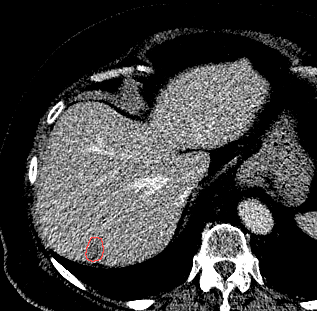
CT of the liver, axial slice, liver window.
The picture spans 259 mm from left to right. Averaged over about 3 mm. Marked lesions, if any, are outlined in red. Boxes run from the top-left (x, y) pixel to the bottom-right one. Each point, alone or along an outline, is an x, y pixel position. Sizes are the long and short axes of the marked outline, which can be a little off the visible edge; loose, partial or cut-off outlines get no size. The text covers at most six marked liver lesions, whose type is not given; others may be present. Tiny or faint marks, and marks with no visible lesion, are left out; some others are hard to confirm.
Description: This slice shows a hypoattenuating focal lesion in the right hepatic lobe, posteriorly, about 19 by 13 mm. Its attenuation is about 65 HU; the adjacent liver is about 90 HU.
IMPRESSION: Hypoattenuating focal lesion in the right hepatic lobe, up to 1.9 cm here.